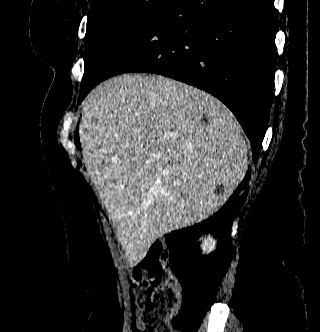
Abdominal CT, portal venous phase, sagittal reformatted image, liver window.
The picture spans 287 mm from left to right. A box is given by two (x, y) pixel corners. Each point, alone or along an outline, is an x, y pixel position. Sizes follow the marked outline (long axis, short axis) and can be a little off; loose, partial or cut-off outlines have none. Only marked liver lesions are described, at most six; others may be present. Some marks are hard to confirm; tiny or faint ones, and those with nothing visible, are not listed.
On this image: This plane shows at least two marked liver lesions. (1) Hypoattenuating lesion, 11 x 10 mm, in the right liver lobe, toward the back, outline (220, 183) (224, 186) (225, 189) (223, 194) (217, 194) (215, 193) (214, 190) (215, 187) (217, 185) (219, 185). (2) 9 mm hypoattenuating focal lesion in the right hepatic lobe, toward the back, outline (205, 114) (209, 116) (209, 121) (207, 123) (203, 123) (201, 121) (202, 116). Lesion 2 is too small to characterize. Lesion 1 is hypoattenuating to the liver parenchyma by about 55 HU (40 versus 95 HU).
Conclusion: Multiple liver lesions in the right lobe, up to 1.1 cm here.